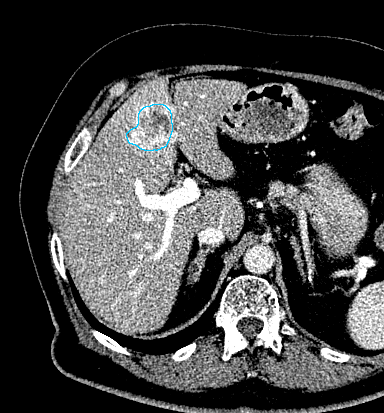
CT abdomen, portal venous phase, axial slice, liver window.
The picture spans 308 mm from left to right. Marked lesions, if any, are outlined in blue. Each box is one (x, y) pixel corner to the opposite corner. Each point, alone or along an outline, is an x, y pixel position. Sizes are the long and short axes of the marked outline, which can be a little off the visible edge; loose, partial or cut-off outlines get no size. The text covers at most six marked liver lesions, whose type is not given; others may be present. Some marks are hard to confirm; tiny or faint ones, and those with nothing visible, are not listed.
Lesion with heterogeneous contrast enhancement in the liver, about 40 x 33 mm. Its values run from about 40 to 150 HU.